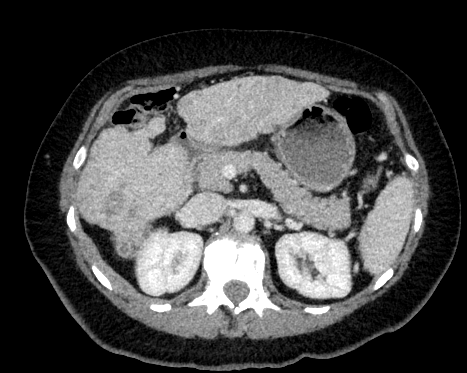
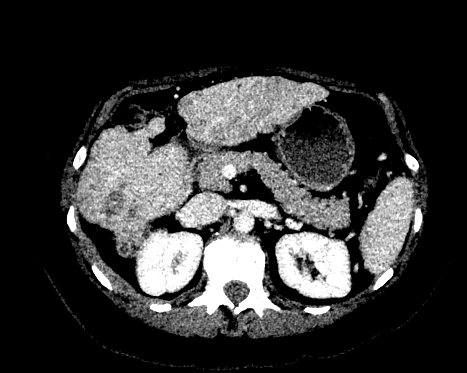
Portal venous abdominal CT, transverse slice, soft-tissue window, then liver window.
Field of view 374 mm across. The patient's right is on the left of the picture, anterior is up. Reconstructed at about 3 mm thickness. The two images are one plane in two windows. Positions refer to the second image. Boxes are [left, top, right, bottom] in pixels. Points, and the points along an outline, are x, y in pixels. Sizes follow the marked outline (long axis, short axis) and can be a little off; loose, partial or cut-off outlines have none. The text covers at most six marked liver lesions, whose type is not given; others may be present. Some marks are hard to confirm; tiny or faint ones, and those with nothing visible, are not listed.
Findings: This slice shows three marked areas, which belong to two liver lesions. (1a) Hypoattenuating part, in the right hepatic lobe, at (113, 203). It is larger on the slices above. (1b) Hypoattenuating part, in the right lobe, at (123, 247). It is larger on the slices above. (2) 7 mm hypoattenuating lesion in the right lobe, within [129, 209, 136, 216]. Part 1a is hypoattenuating to the liver parenchyma by about 30 HU (85 versus 115 HU).
IMPRESSION: Multiple liver lesions in the right lobe. All are hypoattenuating to the liver.